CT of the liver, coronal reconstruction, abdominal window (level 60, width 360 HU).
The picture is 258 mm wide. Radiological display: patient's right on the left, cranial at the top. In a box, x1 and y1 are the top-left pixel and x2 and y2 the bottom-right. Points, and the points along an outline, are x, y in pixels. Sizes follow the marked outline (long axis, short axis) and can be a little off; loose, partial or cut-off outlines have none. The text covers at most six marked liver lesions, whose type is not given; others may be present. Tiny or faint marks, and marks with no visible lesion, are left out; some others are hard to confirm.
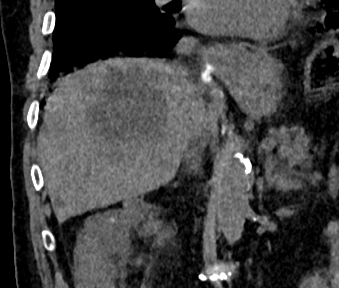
On this image: This plane shows at least two marked liver lesions. (1) Lesion, 75 x 61 mm, in the right hepatic lobe, outline 134,67 156,76 151,83 161,92 165,101 166,123 161,135 151,144 134,150 121,161 112,162 104,156 98,141 92,135 86,121 86,111 96,98 96,91 104,85 104,75 110,68 127,70. (2) 10 x 8 mm lesion in the right liver lobe, subcapsular, outline 57,196 61,197 64,201 64,206 55,206 53,201.
Conclusion: Multiple liver lesions in the right lobe, up to 7.5 cm here.